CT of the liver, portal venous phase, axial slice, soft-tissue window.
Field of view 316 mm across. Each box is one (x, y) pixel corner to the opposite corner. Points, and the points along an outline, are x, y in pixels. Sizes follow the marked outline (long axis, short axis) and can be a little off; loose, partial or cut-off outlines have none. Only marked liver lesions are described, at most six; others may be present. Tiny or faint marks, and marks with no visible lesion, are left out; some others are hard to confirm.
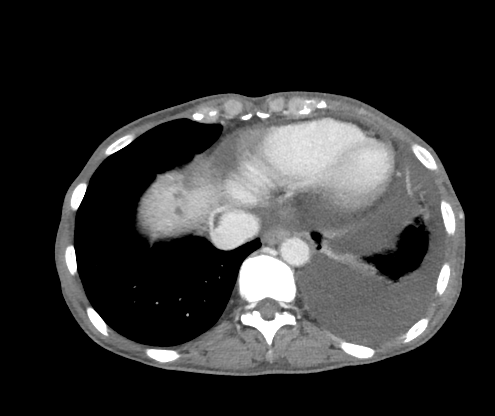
Description: A hypoattenuating lesion is seen in the right hepatic lobe; it measures about 0.3 cm on this slice. It is too small to characterize. Its bounding box is (176, 209) to (180, 213).
IMPRESSION: Hypoattenuating lesion in the right hepatic lobe, 3 mm on this slice.